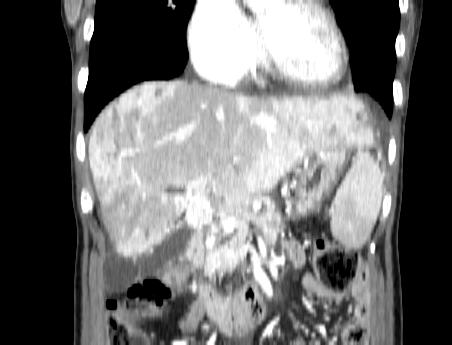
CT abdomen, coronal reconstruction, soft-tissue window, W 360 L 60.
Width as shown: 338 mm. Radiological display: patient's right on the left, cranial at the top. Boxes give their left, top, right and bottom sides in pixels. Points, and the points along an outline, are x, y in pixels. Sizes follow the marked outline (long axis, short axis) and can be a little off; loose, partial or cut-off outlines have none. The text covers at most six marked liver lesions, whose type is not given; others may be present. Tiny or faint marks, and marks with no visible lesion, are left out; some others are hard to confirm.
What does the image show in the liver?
At least four marked liver lesions are seen on this plane. (1) Hypoattenuating mass, in the right hepatic lobe, at (123, 215). (2) 7 mm hypoattenuating lesion in the right liver lobe, within left=155, top=88, right=162, bottom=95. (3) Hypoattenuating focal lesion, in the left liver lobe, at (358, 117). (4) Hypoattenuating focal lesion, in the left hepatic lobe, at (332, 130). This plane passes near its edge. At this size, lesion 2 is too small to characterize.
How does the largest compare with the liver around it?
Lesion 1 is hypoattenuating to the liver parenchyma by about 25 HU (135 versus 160 HU). It is heterogeneous, ranging from about 115 to 170 HU.